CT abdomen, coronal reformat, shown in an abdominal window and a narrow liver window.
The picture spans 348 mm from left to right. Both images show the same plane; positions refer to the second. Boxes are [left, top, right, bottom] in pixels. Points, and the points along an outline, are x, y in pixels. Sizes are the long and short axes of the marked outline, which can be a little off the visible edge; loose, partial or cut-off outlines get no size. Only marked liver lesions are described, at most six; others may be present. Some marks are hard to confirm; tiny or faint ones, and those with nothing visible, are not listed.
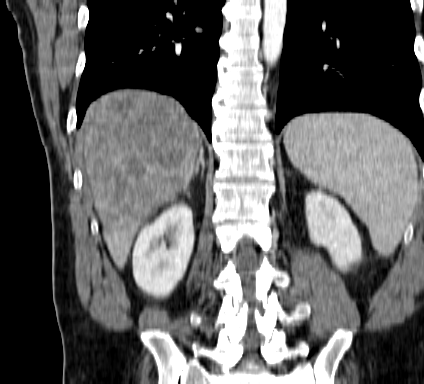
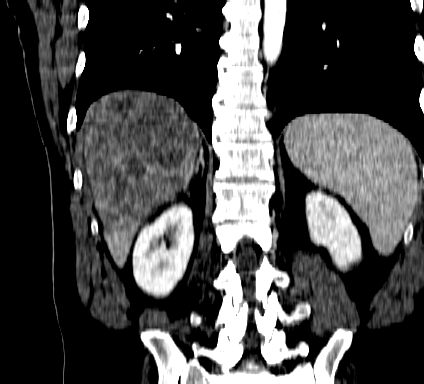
FINDINGS: There is a large lesion in the right lobe. It could be a cluster of lesions or two adjacent lesions that have merged. Position: (157, 138).
IMPRESSION: Large lesion in the right lobe.